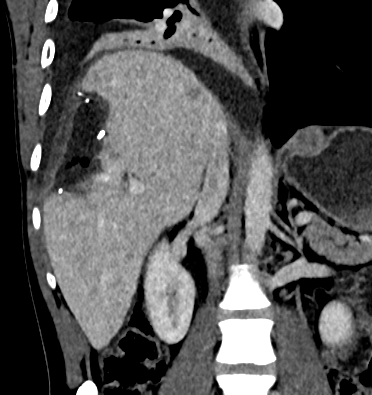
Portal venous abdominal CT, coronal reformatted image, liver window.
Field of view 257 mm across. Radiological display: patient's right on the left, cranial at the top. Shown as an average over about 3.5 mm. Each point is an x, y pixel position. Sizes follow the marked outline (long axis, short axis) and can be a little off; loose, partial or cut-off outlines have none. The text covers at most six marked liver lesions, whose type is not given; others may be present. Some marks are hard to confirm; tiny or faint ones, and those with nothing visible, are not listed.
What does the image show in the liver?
Oval hypoattenuating lesion in the liver, about 1.0 x 0.7 cm.
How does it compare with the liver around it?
It measures about 80 HU against about 105 HU in the liver around it.
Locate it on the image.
Location on the image: (192, 92).